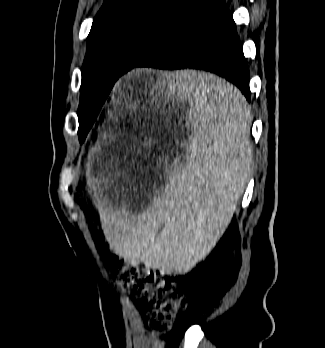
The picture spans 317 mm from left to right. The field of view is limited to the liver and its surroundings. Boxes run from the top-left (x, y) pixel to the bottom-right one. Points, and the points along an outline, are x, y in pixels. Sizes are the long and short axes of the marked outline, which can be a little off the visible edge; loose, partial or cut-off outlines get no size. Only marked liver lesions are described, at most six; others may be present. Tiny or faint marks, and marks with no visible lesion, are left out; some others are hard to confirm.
Abdominal CT, portal venous phase, sagittal reformat, narrow liver window (level 80, width 180 HU).
FINDINGS: Large poorly enhancing, hypoattenuating lesion in the right liver lobe, subcapsular. It measures about 35 HU against about 85 HU in the liver around it. It lies at (148, 135).
Impression: Large poorly enhancing, hypoattenuating lesion in the right liver lobe.